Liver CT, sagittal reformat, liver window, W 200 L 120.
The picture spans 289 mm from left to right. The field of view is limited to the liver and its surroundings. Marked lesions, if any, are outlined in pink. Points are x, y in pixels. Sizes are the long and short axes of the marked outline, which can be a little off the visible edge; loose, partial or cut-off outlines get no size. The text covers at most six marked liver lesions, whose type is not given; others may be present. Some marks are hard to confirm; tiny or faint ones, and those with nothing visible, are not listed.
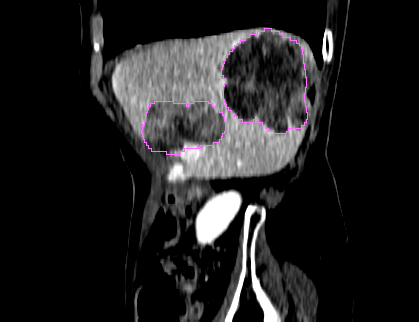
FINDINGS: Two marked liver lesions are seen on this plane. (1) Hypoattenuating mass, 73 x 57 mm, in the right hepatic lobe, at (265, 78). (2) 57 x 36 mm hypoattenuating mass in the right hepatic lobe, at (169, 127). Lesion 1 is hypoattenuating to the liver parenchyma by about 90 HU (55 versus 145 HU). It is heterogeneous, ranging from about 25 to 95 HU. It is well circumscribed.
IMPRESSION: Two liver lesions in the right lobe, the largest 7.3 cm on this plane.